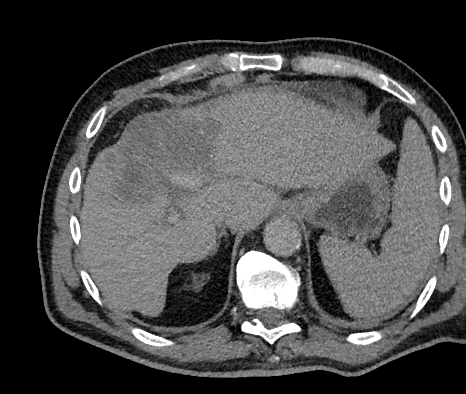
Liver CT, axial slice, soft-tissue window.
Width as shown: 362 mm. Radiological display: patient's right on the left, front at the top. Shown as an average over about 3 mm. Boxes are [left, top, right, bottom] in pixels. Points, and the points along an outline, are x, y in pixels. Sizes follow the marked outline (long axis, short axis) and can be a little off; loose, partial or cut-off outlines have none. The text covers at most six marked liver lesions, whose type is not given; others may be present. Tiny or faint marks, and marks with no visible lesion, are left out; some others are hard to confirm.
{"findings": "A lobulated hypoattenuating lesion is seen mainly in the right lobe; it measures about 106 x 67 mm overall on this slice.", "appearance": "It measures about 45 HU against about 70 HU in the liver around it. It could be a cluster of lesions or two adjacent lesions that have merged.", "position": "It lies within [104, 103, 220, 205].", "impression": "Lobulated hypoattenuating lesion, 10.6 cm, mainly in the right lobe."}